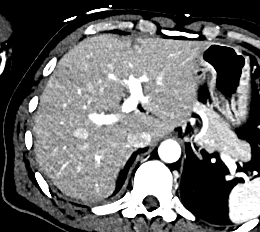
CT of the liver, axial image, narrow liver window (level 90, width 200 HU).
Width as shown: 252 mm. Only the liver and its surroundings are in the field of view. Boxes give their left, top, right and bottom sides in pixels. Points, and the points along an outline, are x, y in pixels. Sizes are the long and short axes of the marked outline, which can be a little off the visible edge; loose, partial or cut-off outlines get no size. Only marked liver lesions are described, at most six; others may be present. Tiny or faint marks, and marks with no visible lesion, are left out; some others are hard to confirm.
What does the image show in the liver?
This slice shows a hypoattenuating focal lesion in the left hepatic lobe. It is larger on the slices above.
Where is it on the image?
Location on the image: (134, 43).